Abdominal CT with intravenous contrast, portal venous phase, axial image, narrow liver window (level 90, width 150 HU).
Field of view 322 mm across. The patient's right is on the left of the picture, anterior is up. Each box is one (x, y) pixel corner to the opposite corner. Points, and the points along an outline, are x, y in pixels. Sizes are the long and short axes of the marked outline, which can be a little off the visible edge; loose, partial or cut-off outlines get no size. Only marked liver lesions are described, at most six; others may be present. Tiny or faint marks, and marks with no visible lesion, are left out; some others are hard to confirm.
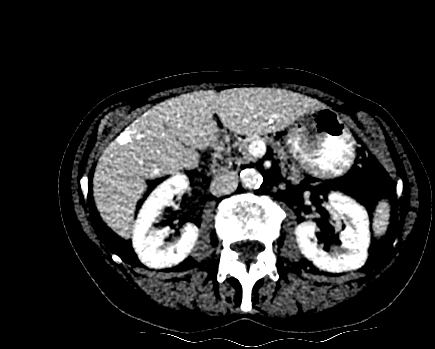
FINDINGS: There is a markedly hyperattenuating lesion in the right lobe, measuring about 10 by 9 mm. A markedly hyperattenuating focus of over 300 HU lies within it at (123, 138). Its edge follows 121,133 125,133 128,136 128,141 124,145 119,145 117,143 117,136.
IMPRESSION: Markedly hyperattenuating lesion in the right lobe, up to 1.0 cm here.